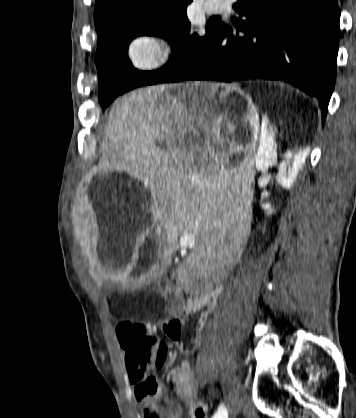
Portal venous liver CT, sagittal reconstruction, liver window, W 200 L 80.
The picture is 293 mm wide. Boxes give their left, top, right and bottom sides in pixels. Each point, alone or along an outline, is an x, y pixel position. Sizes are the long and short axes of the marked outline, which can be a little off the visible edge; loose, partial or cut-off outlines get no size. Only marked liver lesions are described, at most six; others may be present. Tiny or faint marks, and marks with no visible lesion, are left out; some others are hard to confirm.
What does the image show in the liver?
There are three marked areas on this plane; they are parts of two liver lesions. (1) 9.5 x 7.7 cm hypoattenuating mass lesion in the liver, within left=154, top=83, right=257, bottom=174. (2a) Large hypoattenuating part in the liver, at (122, 204). (2b) Hypoattenuating part, in the liver, at (148, 255).
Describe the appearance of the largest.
Lesion 1 measures about 65 HU against about 100 HU in the liver around it. It enhances only in part, measuring from about 30 to 95 HU.